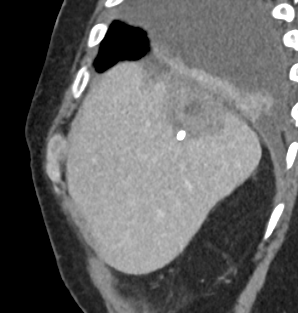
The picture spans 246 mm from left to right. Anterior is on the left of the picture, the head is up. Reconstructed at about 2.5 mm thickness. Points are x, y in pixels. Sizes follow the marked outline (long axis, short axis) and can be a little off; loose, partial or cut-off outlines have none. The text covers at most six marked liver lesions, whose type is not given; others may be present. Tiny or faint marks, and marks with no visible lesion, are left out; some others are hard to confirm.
CT of the upper abdomen with intravenous contrast, portal venous phase, sagittal reformatted image, soft-tissue window.
Findings: Large hypoattenuating lesion in the right lobe. It is hypoattenuating to the liver parenchyma by about 35 HU (65 versus 100 HU). It contains markedly hyperattenuating material (over 1000 HU). It lies at (190, 107).
Conclusion: Large hypoattenuating lesion in the right lobe.